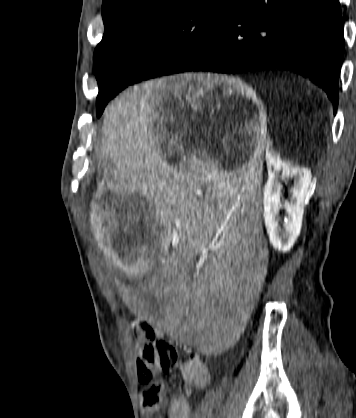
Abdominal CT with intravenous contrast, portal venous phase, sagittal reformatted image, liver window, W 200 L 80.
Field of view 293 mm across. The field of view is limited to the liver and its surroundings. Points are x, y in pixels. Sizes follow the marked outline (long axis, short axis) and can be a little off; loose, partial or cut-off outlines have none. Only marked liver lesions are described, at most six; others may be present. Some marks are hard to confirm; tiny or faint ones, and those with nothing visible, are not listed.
On this image: Two focal liver lesions are marked on this plane. (1) Large hypoattenuating lesion in the right hepatic lobe, at (195, 125). (2) Large hypoattenuating, poorly enhancing lesion mainly in the right lobe, at (136, 234). Lesion 1 measures about 45 HU against about 95 HU in the liver around it. It is partially enhancing, ranging from about 20 to 85 HU.
Conclusion: Multiple liver lesions in the right lobe.